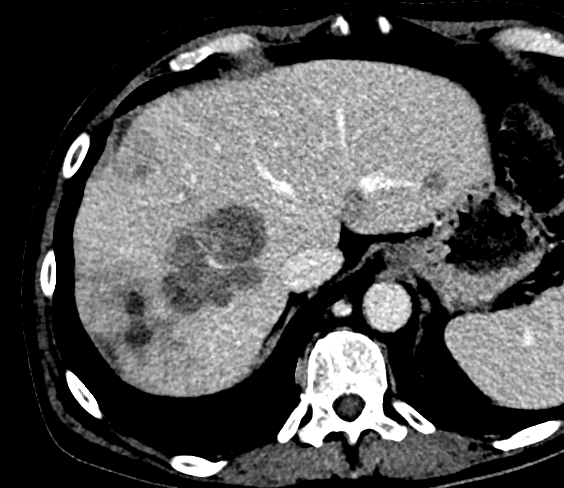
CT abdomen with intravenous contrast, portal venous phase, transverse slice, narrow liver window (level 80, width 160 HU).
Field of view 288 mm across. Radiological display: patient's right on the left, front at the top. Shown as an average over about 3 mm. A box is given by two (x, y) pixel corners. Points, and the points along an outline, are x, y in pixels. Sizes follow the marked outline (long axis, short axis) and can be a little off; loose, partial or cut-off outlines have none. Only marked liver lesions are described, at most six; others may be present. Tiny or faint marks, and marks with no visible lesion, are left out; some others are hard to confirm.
Findings: This slice shows five marked areas, which belong to four liver lesions. (1a) Poorly enhancing, hypoattenuating part, 67 x 48 mm, mostly in the right hepatic lobe, outline (226, 203) (249, 206) (255, 209) (263, 218) (266, 240) (263, 249) (255, 259) (261, 274) (260, 280) (252, 287) (236, 291) (226, 305) (206, 305) (189, 314) (177, 313) (167, 304) (161, 290) (162, 279) (168, 267) (166, 255) (173, 237) (180, 227) (210, 209). (1b) Hypoattenuating part in the right lobe, at (141, 331). (2) Hypoattenuating lesion, 16 x 12 mm, in the left liver lobe, outline (352, 189) (361, 191) (366, 199) (366, 206) (362, 215) (354, 219) (347, 218) (342, 213) (344, 195). (3) Round hypoattenuating lesion, 12 x 10 mm, in the left hepatic lobe, outline (431, 172) (438, 172) (445, 182) (440, 191) (429, 190) (423, 186) (424, 177). (4) Hypoattenuating focal lesion in the right lobe, anteriorly, at (140, 167). This slice passes near its upper end. Part 1a measures about 60 HU against about 100 HU in the liver around it.
IMPRESSION: Multiple liver lesions in both lobes. All are hypoattenuating to the liver.